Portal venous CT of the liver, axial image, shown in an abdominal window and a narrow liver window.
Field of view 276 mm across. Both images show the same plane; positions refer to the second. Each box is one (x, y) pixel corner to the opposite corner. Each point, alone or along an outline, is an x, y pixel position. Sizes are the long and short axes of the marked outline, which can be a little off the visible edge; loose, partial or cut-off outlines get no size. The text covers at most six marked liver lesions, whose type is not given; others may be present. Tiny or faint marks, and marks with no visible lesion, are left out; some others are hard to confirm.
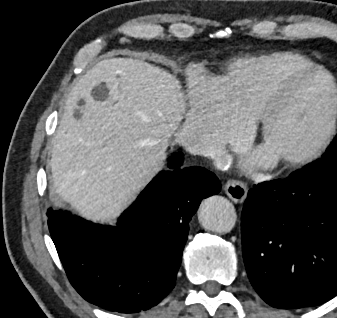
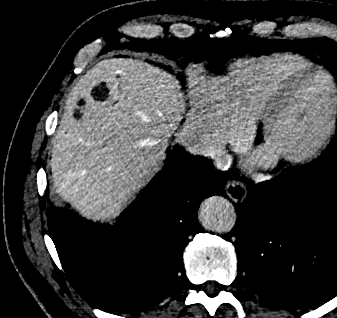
- Findings: Two focal liver lesions are marked on this slice. (1) Round hypoattenuating lesion, 16 by 15 mm, in the liver, outline 101,82 103,82 107,87 108,95 104,100 97,100 91,95 91,91 97,84. (2) 17 by 8 mm hypoattenuating focal lesion in the right hepatic lobe, outline 80,99 84,100 84,105 82,108 82,115 80,118 77,119 73,116 73,113 77,107 77,102.
- Appearance: Lesion 1's attenuation is about 15 HU; the adjacent liver is about 120 HU. Its margin is well defined.
- Impression: Two liver lesions, the largest 1.7 cm on this slice.